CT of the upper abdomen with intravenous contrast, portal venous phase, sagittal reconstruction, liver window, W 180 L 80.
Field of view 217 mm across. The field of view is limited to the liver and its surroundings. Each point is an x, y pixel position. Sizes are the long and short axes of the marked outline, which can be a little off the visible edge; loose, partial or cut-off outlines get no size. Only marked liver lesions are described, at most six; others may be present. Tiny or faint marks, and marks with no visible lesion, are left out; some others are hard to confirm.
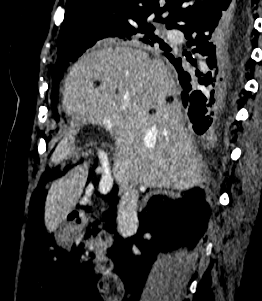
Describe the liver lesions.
Four focal liver lesions are marked on this plane. (1) 3.3 x 1.8 cm ovoid hypoattenuating focal lesion in the liver, at (90, 133). (2) 0.7 cm hypoattenuating focal lesion in the liver, at (169, 99). (3) 0.6 cm hypoattenuating lesion in the liver, at (96, 83). (4) 0.4 cm hypoattenuating focal lesion in the liver, at (151, 111). At this size, lesions 2, 3 and 4 are too small to characterize.
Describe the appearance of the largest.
Lesion 1's attenuation is about 15 HU; the adjacent liver is about 85 HU.